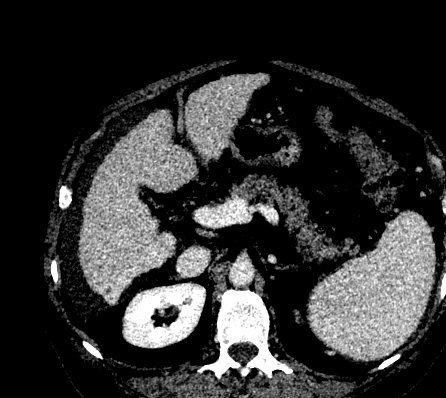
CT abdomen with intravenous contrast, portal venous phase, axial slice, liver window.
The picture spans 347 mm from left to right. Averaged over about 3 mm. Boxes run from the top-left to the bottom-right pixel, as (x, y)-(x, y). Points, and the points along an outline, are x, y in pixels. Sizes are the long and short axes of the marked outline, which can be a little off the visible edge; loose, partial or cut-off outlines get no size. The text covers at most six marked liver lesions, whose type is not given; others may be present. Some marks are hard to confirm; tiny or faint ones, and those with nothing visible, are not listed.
Description: A hypoattenuating lesion is seen in the right liver lobe, toward the back; it measures about 0.3 cm on this slice. It is too small to characterize. Its bounding box is (106, 289)-(109, 292).
Summary: Hypoattenuating lesion in the right liver lobe, 3 mm on this slice.